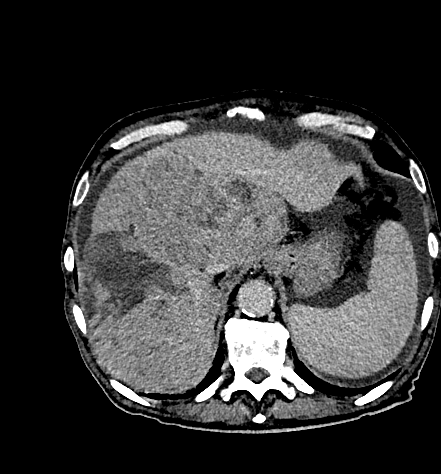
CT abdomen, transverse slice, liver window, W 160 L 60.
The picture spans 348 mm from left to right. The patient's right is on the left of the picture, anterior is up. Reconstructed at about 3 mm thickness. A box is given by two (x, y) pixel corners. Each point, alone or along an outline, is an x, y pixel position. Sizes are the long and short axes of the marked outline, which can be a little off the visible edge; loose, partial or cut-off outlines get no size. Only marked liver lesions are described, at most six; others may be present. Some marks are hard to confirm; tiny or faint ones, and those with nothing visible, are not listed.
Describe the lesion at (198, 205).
Large lobulated nearly isoattenuating lesion in the liver. Its attenuation is about 60 HU; the adjacent liver is about 65 HU. It may consist of adjoining lesions.
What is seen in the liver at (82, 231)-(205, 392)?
Oval heterogeneous mass mostly in the right hepatic lobe, about 137 by 89 mm. It is heterogeneous, ranging from about 20 to 75 HU.